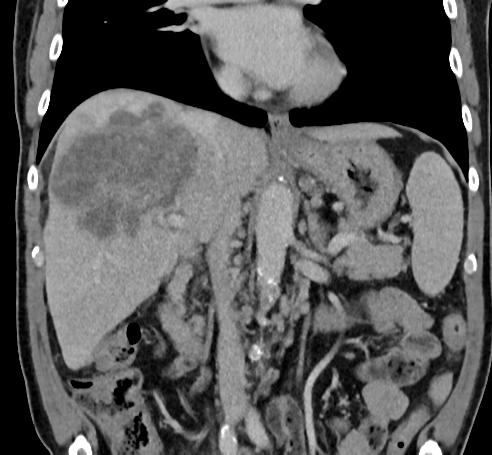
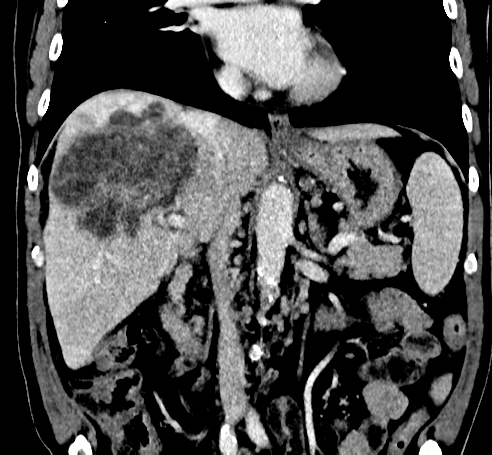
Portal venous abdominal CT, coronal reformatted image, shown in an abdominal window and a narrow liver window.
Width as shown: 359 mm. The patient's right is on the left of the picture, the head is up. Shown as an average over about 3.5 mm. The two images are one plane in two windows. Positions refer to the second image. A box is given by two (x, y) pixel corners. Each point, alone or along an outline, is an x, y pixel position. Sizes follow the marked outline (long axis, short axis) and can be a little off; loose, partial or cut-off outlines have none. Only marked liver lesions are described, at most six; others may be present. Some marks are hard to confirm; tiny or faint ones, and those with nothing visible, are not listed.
Description: Poorly enhancing, hypoattenuating mass in the right lobe, about 111 x 82 mm. Its attenuation is about 45 HU; the adjacent liver is about 95 HU. It lies within (52, 101)-(197, 239).
Impression: Poorly enhancing, hypoattenuating mass, 11.1 cm, in the right lobe.